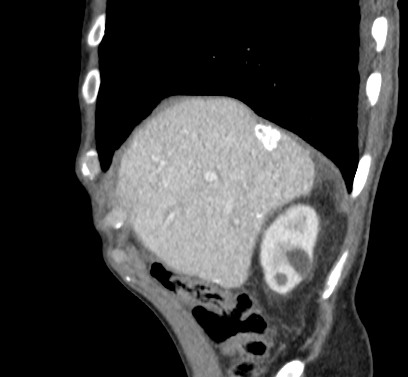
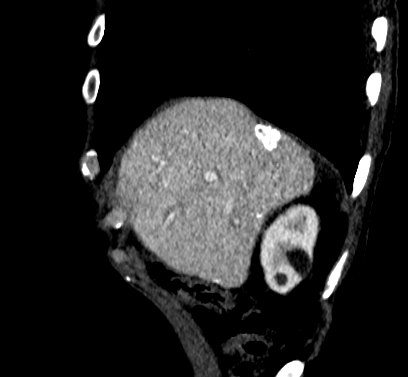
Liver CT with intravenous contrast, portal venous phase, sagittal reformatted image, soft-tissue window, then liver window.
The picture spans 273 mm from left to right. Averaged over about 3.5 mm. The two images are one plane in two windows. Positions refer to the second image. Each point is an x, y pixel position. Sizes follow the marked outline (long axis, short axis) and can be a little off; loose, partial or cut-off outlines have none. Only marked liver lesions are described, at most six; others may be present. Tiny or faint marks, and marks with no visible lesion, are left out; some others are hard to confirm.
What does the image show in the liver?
This plane shows a markedly hyperattenuating lesion in the right hepatic lobe, toward the back, subcapsular, about 1.8 x 1.6 cm.
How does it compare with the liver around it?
It contains markedly hyperattenuating material (over 300 HU).